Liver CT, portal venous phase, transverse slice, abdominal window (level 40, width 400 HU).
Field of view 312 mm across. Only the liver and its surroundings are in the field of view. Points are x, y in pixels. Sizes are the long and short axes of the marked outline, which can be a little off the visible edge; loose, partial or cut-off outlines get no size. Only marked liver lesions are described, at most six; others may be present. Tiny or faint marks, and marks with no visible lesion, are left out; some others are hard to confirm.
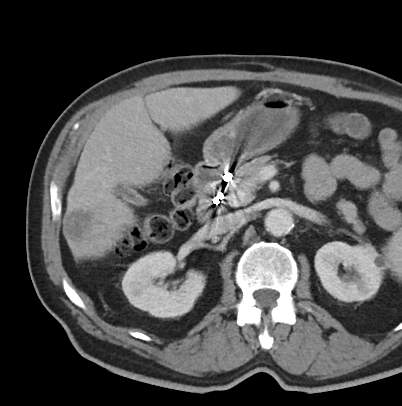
Description: This slice shows a poorly enhancing, hypoattenuating lesion in the right hepatic lobe, subcapsular. It is larger on the slices above. It measures about 45 HU against about 85 HU in the liver around it. It lies at (79, 226).
Conclusion: Poorly enhancing, hypoattenuating lesion in the right hepatic lobe.